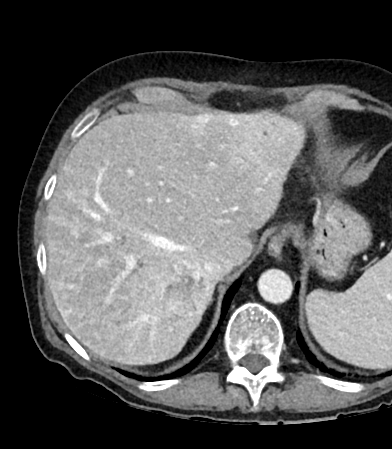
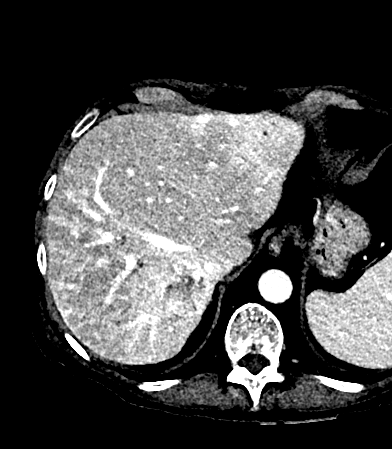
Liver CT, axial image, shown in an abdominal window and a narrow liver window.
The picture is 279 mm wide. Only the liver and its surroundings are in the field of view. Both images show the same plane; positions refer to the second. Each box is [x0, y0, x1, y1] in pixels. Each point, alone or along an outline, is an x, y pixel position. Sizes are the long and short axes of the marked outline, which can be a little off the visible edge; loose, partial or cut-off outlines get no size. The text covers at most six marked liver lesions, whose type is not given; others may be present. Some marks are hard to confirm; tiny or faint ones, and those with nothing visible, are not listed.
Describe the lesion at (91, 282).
Faintly hypoattenuating focal lesion in the right hepatic lobe. Its attenuation is about 110 HU; the adjacent liver is about 125 HU.
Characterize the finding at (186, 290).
Hypoattenuating mass lesion mostly in the right hepatic lobe. Its attenuation is about 120 HU; the adjacent liver is about 150 HU. Its attenuation is heterogeneous, from about 80 to 150 HU.